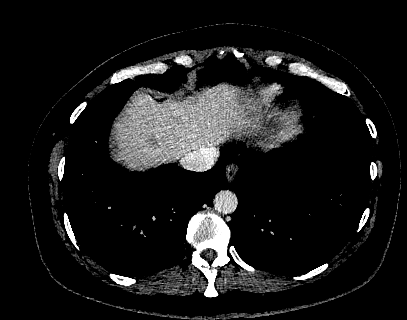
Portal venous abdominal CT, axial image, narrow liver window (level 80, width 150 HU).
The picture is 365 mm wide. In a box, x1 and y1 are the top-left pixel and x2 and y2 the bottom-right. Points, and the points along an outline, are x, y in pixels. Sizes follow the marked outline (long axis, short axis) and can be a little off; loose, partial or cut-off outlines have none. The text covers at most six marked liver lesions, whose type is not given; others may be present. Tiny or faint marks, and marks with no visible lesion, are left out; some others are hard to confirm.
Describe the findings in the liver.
There is a hypoattenuating lesion in the liver, measuring about 9 x 7 mm.
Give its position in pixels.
Position: x1=149 y1=136 x2=157 y2=145.